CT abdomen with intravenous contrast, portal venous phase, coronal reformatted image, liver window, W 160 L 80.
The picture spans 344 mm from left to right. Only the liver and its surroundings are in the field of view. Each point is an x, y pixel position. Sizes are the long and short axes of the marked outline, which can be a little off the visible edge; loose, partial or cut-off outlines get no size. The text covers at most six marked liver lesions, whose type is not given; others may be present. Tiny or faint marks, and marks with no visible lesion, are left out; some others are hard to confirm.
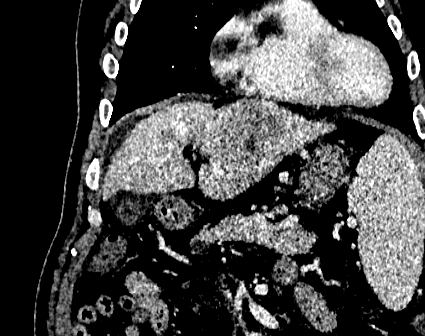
- Findings: This plane shows a round hypoattenuating lesion in the left liver lobe, about 5.8 x 5.0 cm.
- Appearance: It is hypoattenuating to the liver parenchyma by about 20 HU (80 versus 100 HU). It shows heterogeneous contrast enhancement, from about 40 to 110 HU.
- Impression: Round hypoattenuating lesion in the left liver lobe, 5.8 cm on this plane.